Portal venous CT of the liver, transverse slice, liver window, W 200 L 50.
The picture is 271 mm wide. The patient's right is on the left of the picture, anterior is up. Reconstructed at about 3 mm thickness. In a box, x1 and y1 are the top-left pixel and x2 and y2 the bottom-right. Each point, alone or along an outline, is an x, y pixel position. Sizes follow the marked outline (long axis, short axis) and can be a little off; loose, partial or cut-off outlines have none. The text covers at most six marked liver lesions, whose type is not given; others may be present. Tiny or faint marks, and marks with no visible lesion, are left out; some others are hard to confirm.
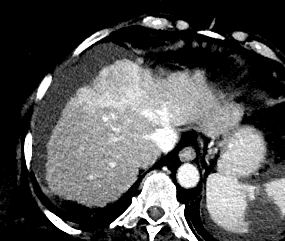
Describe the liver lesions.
A large slightly hyperattenuating mass lesion is seen in the liver.
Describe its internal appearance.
Its attenuation is about 100 HU; the adjacent liver is about 85 HU.
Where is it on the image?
Position: (117, 85).